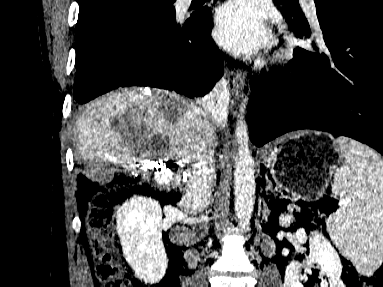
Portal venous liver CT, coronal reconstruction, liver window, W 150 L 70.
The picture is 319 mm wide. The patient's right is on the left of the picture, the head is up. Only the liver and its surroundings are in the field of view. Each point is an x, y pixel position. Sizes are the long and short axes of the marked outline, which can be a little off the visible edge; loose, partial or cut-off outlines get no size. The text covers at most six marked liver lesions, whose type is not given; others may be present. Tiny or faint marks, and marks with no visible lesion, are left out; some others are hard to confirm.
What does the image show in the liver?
This plane shows two marked liver lesions. (1) Lobulated hypoattenuating mass in the right liver lobe, 55 x 37 mm overall, at (141, 144). (2) 29 x 24 mm hypoattenuating, poorly enhancing lesion in the right hepatic lobe, subcapsular, at (171, 108).
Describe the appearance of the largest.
Lesion 1 measures about 60 HU against about 95 HU in the liver around it. It may consist of adjoining lesions.